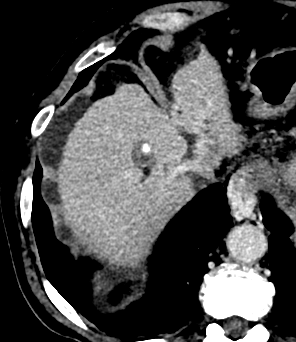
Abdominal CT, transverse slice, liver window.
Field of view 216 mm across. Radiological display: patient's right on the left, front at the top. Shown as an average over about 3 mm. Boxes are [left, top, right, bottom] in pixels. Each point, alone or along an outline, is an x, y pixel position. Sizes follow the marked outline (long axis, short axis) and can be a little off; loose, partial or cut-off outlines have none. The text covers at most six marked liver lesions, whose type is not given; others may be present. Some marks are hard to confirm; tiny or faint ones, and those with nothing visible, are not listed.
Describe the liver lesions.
This slice shows a heterogeneous lesion in the liver, about 21 by 17 mm.
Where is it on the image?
It lies within [132, 140, 154, 167].